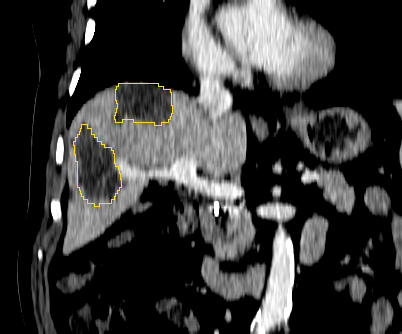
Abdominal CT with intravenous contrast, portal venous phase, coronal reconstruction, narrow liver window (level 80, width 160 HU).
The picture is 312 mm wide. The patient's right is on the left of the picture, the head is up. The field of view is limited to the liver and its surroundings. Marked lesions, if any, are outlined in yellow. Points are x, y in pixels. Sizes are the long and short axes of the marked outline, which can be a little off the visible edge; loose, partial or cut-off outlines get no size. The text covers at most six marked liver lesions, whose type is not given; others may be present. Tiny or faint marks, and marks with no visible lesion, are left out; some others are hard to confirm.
One marked liver lesion appears as two separate parts on this plane. (1a) 64 by 33 mm hypoattenuating, poorly enhancing part in the right liver lobe, at (98, 178). (1b) 48 by 36 mm hypoattenuating part in the right lobe, subcapsular, at (142, 102). Part 1a measures about 35 HU against about 85 HU in the liver around it.